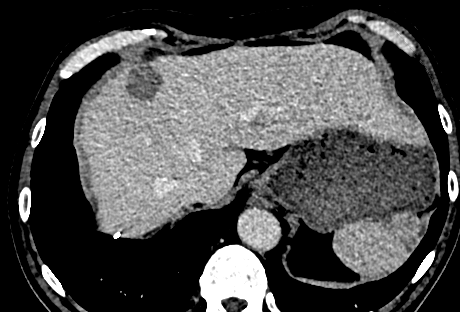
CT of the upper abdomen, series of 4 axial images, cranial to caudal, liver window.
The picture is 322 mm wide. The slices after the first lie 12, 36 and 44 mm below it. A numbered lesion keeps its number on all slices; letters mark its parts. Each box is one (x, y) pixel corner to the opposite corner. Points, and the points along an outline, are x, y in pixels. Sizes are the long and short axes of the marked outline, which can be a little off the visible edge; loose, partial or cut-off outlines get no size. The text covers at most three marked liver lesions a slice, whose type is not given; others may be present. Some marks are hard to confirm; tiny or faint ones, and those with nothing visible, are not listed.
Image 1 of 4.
(1) Hypoattenuating lesion in the liver, about 27 by 26 mm. Its attenuation is about 60 HU; the adjacent liver is about 100 HU. Its bounding box is (125, 64) to (162, 100).
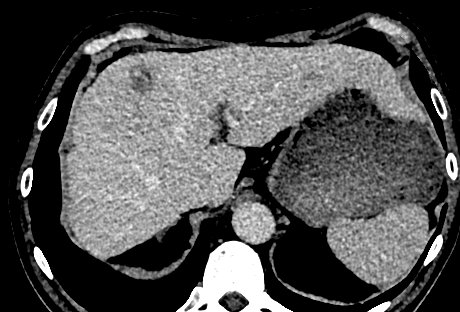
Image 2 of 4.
(1) This slice shows a hypoattenuating lesion in the liver, about 22 by 18 mm. Its attenuation is about 70 HU; the adjacent liver is about 100 HU. Location on the image: (130, 64) to (155, 93).
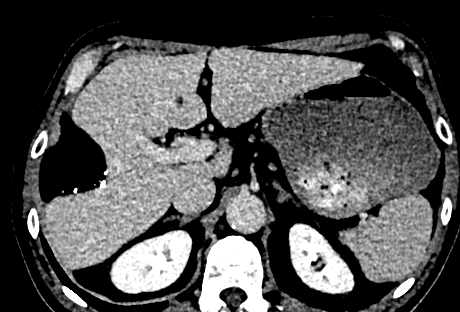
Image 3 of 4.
(2) This slice shows a hypoattenuating lesion in the liver, about 6 mm. It lies within (176, 97) to (183, 105).
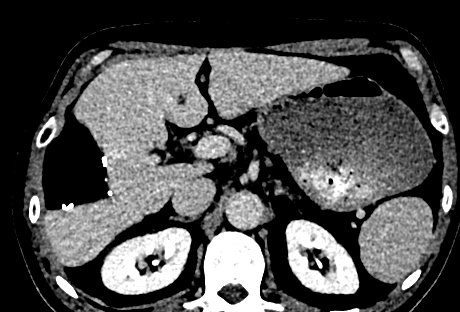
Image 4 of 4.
(2) Hypoattenuating lesion in the liver, about 7 mm. Its bounding box is (177, 95) to (185, 104).
Conclusion: Two marked liver lesions are seen on these slices. The largest is 2.7 x 2.9 x 3.2 cm in extent (transverse x anteroposterior x craniocaudal), about 12 mL.